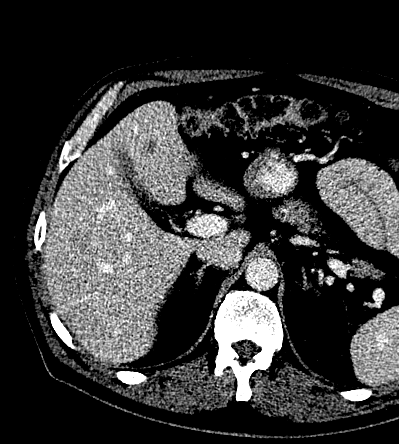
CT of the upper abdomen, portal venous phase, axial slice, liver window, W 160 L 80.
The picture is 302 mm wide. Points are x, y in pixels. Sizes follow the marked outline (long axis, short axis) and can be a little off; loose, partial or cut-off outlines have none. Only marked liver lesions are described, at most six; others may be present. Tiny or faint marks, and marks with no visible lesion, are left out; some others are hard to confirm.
Hypoattenuating lesion in the liver. This slice passes near its upper end. Its attenuation is about 60 HU; the adjacent liver is about 100 HU. Location on the image: (149, 147).